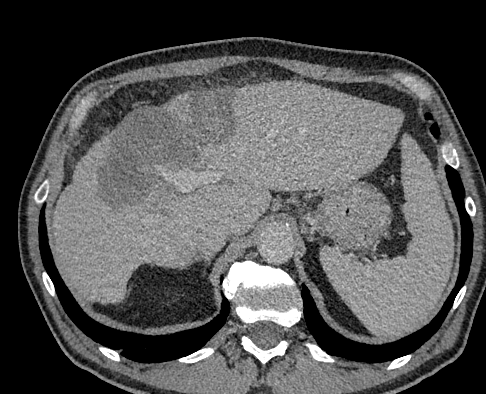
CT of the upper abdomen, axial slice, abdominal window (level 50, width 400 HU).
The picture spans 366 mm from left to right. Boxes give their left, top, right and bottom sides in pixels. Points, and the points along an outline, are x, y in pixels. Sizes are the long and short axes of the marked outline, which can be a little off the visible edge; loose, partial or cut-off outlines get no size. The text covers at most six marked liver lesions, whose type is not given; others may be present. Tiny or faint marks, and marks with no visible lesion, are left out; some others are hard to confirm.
FINDINGS: There is a lobulated hypoattenuating mass lesion in the liver, measuring about 127 by 57 mm overall. Its attenuation is about 35 HU; the adjacent liver is about 80 HU. It may consist of adjoining lesions. Outline: (198, 89) (232, 93) (236, 119) (233, 135) (218, 144) (201, 146) (199, 161) (192, 167) (160, 167) (161, 192) (152, 192) (141, 203) (112, 207) (103, 201) (97, 191) (96, 170) (117, 128) (134, 112) (151, 108) (186, 122) (190, 118) (189, 95).
Impression: Lobulated hypoattenuating mass lesion, 12.7 cm, in the liver.